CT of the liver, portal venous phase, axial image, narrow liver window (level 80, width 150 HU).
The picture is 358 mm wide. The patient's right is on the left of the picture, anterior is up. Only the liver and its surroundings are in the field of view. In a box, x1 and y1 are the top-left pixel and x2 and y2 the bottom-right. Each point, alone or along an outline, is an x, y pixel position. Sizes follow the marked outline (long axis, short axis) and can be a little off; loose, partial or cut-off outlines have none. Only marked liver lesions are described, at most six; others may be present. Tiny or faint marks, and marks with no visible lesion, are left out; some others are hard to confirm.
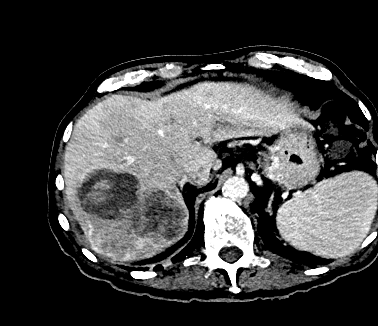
A large hypoattenuating, poorly enhancing mass lesion is seen in the right lobe. It measures about 55 HU against about 100 HU in the liver around it. It lies at (116, 198).